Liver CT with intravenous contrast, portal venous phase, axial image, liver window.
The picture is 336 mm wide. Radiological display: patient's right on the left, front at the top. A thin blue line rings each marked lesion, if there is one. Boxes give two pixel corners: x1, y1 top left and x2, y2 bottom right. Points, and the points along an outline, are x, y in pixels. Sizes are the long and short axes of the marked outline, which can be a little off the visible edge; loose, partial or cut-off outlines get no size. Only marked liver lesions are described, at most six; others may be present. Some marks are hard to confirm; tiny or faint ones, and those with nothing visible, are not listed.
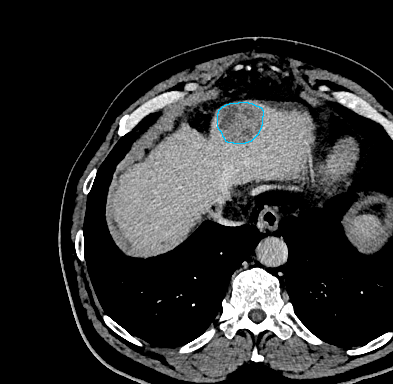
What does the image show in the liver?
Round poorly enhancing, hypoattenuating lesion in the left liver lobe, about 40 by 37 mm.
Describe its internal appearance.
It measures about 55 HU against about 90 HU in the liver around it.